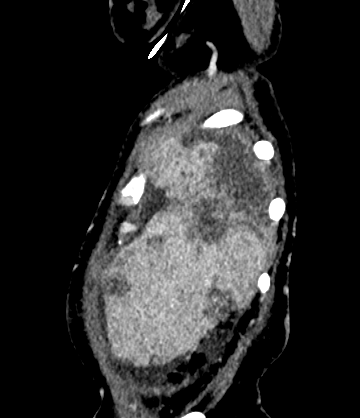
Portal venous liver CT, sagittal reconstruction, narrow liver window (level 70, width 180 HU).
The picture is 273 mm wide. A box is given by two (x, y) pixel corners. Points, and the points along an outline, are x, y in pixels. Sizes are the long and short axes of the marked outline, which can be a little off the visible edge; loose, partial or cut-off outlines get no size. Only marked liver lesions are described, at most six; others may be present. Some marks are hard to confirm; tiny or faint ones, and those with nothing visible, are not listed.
Findings: At least three marked liver lesions are seen on this plane. (1) Large hypoattenuating mass, in the right hepatic lobe, at (232, 185). (2) Poorly enhancing, hypoattenuating lesion, 28 by 25 mm, in the right liver lobe, outline (214, 286) (220, 289) (230, 290) (235, 301) (235, 313) (232, 316) (220, 321) (212, 321) (204, 314) (204, 310) (207, 306) (207, 296) (209, 290). (3) 22 by 19 mm rounded poorly enhancing, hypoattenuating focal lesion in the right lobe, anteriorly, outline (116, 272) (124, 274) (131, 285) (130, 289) (126, 295) (121, 297) (106, 296) (102, 289) (103, 278) (108, 276) (109, 274). Lesion 1's attenuation is about 50 HU; the adjacent liver is about 90 HU. It enhances only in part, measuring from about 30 to 85 HU.
Conclusion: Multiple liver lesions in the right lobe. All are hypoattenuating to the liver.